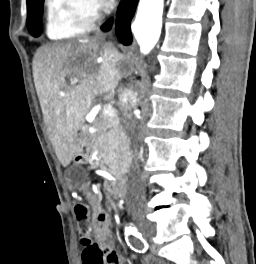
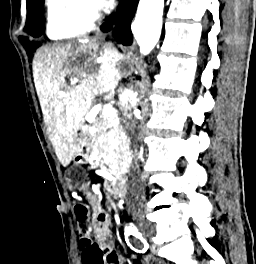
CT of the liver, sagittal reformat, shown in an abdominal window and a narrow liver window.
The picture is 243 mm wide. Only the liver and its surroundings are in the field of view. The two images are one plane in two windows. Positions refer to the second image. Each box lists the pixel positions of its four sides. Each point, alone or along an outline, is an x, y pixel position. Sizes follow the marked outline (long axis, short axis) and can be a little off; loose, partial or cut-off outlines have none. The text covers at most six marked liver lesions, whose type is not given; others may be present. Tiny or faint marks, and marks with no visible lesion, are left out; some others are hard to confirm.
This plane shows two marked liver lesions. (1) Hypoattenuating lesion, 35 by 32 mm, in the left hepatic lobe, outline (74, 48) (77, 51) (84, 51) (87, 48) (88, 50) (92, 51) (91, 52) (93, 54) (95, 62) (98, 65) (97, 71) (95, 73) (70, 77) (67, 79) (66, 77) (68, 72) (66, 70) (64, 70) (62, 67) (66, 58) (71, 54) (71, 51). (2) Hypoattenuating focal lesion, 18 by 15 mm, in the liver, outline (121, 60) (127, 60) (134, 64) (135, 65) (134, 70) (127, 75) (120, 74) (116, 65). Lesion 1 is hypoattenuating to the liver parenchyma by about 35 HU (65 versus 100 HU).